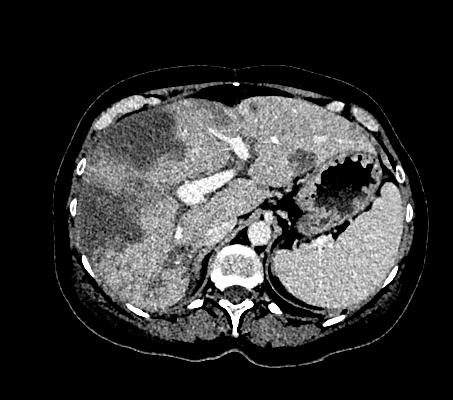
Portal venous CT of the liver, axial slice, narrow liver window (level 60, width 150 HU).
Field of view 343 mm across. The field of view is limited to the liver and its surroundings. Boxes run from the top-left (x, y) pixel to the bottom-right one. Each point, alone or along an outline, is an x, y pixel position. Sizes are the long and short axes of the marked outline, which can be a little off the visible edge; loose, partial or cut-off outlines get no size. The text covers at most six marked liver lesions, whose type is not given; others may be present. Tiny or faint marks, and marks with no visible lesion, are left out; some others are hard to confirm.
{"findings": "There are six marked areas on this slice; they are parts of five liver lesions. (1a) Large poorly enhancing, hypoattenuating part, mostly in the right hepatic lobe, at (109, 221). (1b) 28 by 18 mm oval hypoattenuating, poorly enhancing part mostly in the right hepatic lobe, within (162, 245) to (196, 269). (2) Round hypoattenuating, poorly enhancing lesion, 22 by 19 mm, in the left lobe, within (288, 149) to (315, 174). (3) Hypoattenuating focal lesion in the right liver lobe, posteriorly, at (152, 285). (4) Hypoattenuating lesion in the left liver lobe, at (221, 118). (5) Hypoattenuating lesion, in the left liver lobe, at (253, 105). This slice passes near its upper end.", "appearance": "Part 1a is hypoattenuating to the liver parenchyma by about 40 HU (35 versus 75 HU). Its outline is notched, as when neighboring lesions touch.", "impression": "Multiple liver lesions in both lobes. All are hypoattenuating to the liver."}